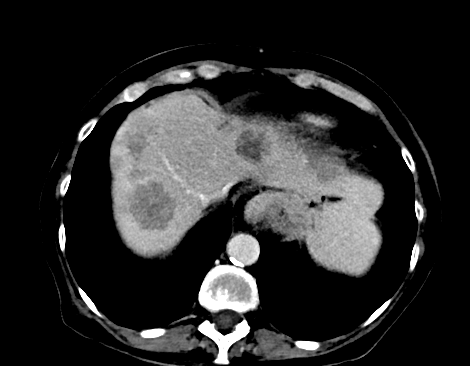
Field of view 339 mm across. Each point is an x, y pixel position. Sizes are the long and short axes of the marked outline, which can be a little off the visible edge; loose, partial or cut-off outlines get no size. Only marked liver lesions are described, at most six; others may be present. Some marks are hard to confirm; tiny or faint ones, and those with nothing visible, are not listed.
Abdominal CT, transverse slice, liver window.
There are six marked areas on this slice; they are parts of five liver lesions. (1a) Rounded hypoattenuating part, 3.7 x 3.2 cm, in the liver, at (151, 206). (2) Hypoattenuating lesion in the left liver lobe, at (328, 163). (3) Rounded hypoattenuating focal lesion, in the left liver lobe, at (253, 145). It is larger on the slices below. (4) Mildly hypoattenuating lesion, in the liver, at (134, 140). (1b) 1.0 x 0.9 cm rounded hypoattenuating part in the liver, at (136, 173). (5) Hypoattenuating lesion in the left lobe, at (225, 124). Part 1a measures about 80 HU against about 110 HU in the liver around it.